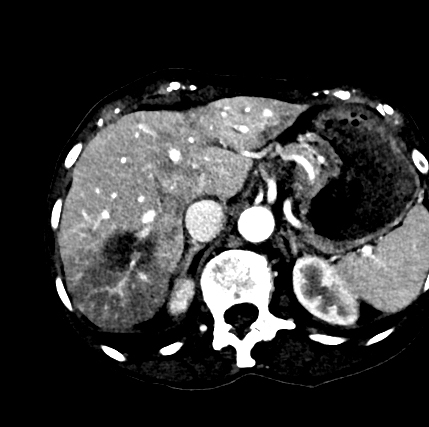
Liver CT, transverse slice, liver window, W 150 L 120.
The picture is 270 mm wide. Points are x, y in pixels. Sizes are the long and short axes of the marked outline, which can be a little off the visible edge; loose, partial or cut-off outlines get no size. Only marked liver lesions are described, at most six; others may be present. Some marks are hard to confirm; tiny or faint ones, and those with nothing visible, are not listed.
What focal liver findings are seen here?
Hypoattenuating lesion in the right hepatic lobe, about 34 x 24 mm.
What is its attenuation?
It is hypoattenuating to the liver parenchyma by about 60 HU (65 versus 125 HU). It is heterogeneous, ranging from about 45 to 110 HU.